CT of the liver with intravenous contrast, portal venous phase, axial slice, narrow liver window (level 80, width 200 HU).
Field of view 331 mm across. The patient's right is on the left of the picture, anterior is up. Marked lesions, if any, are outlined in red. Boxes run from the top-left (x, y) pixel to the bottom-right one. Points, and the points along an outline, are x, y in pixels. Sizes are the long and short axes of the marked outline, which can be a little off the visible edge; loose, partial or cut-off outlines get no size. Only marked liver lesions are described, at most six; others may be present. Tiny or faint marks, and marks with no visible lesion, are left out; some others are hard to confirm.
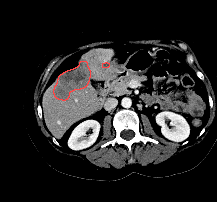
- Findings: One marked liver lesion appears as two separate parts on this slice. (1a) 69 x 35 mm hypoattenuating part mostly in the right hepatic lobe, at (78, 78). (1b) 9 x 6 mm hypoattenuating part in the liver, at (104, 65).
- Appearance: Part 1a measures about 65 HU against about 90 HU in the liver around it.